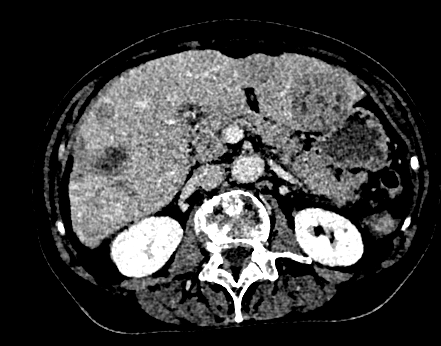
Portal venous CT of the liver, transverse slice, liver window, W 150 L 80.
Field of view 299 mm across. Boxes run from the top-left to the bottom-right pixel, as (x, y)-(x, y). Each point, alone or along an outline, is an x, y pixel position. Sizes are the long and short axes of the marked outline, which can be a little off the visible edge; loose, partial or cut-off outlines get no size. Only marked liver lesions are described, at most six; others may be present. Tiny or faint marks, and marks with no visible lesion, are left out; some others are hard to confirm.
FINDINGS: There are four marked areas on this slice; they are parts of three liver lesions. (1) Slightly hypoattenuating lesion, 44 x 41 mm, in the left lobe, within (291, 72)-(348, 130). (2a) Oval hypoattenuating, poorly enhancing part, in the right hepatic lobe, at (112, 160). This slice passes near its lower end. (3) Rounded mildly hypoattenuating lesion, 21 x 19 mm, in the left hepatic lobe, abutting the liver capsule, within (244, 56)-(273, 83). (2b) Hypoattenuating part in the right lobe, anteriorly, at (103, 112). It is larger on the slices above. Lesion 1 is hypoattenuating to the liver parenchyma by about 15 HU (75 versus 90 HU).
Conclusion: Multiple liver lesions in both lobes, up to 4.4 cm here. All are hypoattenuating to the liver.